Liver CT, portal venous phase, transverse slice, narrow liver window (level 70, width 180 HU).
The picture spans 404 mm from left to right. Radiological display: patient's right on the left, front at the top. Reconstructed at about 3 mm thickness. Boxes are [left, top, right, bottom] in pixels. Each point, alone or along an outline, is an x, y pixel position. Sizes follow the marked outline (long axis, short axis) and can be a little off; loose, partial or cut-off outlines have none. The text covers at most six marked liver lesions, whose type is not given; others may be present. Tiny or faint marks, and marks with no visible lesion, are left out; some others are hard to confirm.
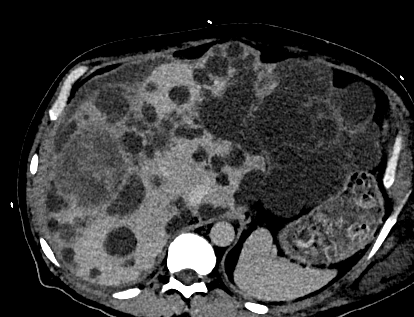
One marked liver lesion appears as ten separate parts on this slice. (1a) Hypoattenuating part, 338 x 178 mm overall, in the liver, subcapsular, within [46, 42, 378, 223]. (1b) Hypoattenuating part in the liver, 58 x 30 mm overall, outline 178,197 181,197 184,200 193,214 197,214 199,208 205,205 220,207 222,210 220,213 213,217 203,216 203,224 191,224 187,227 180,227 176,230 175,235 172,235 167,231 167,224 176,214 171,206 171,203. (1c) 39 x 31 mm hypoattenuating part in the right liver lobe, posteriorly, within [105, 227, 136, 266]. (1d) Hypoattenuating part, 41 x 19 mm overall, in the right hepatic lobe, posteriorly, outline 86,216 87,216 87,220 85,225 77,230 75,234 69,240 65,240 60,236 60,234 58,232 52,232 47,227 47,221 51,217 55,218 60,223 64,224 65,223 71,223 76,219 83,218. (1e) Round hypoattenuating part, 19 x 18 mm, in the left lobe, within [170, 87, 188, 103]. (1f) Ovoid hypoattenuating part, 22 x 14 mm, in the right hepatic lobe, posteriorly, within [60, 246, 75, 266]. Part 1a measures about 15 HU against about 65 HU in the liver around it. It may consist of adjoining lesions.